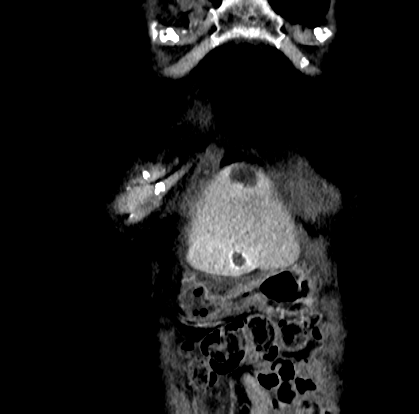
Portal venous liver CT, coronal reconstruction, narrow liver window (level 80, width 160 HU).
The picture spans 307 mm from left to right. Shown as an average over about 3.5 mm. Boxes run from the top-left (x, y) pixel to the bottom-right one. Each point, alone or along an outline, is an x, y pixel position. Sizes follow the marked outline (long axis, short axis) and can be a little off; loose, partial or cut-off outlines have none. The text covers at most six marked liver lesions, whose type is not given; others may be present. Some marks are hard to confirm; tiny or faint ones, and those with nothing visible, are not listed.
On this image: Two marked liver lesions are seen on this plane. (1) Oval poorly enhancing, hypoattenuating lesion, 2.4 x 1.9 cm, in the left lobe, subcapsular, outline 236,162 249,162 257,168 259,179 256,185 246,187 230,181 228,176 228,169. (2) Hypoattenuating, poorly enhancing lesion, 1.1 x 0.8 cm, in the left hepatic lobe, outline 234,253 239,253 242,255 243,264 234,264. Lesion 1's attenuation is about 40 HU; the adjacent liver is about 100 HU.
Summary: Two liver lesions in the left lobe, the largest 2.4 cm on this plane.